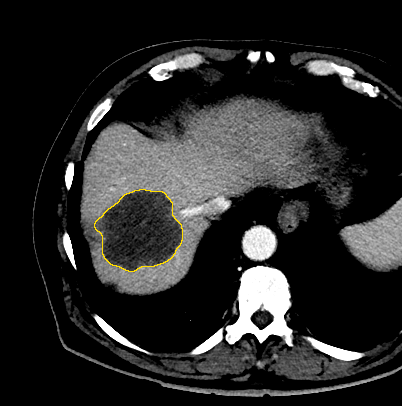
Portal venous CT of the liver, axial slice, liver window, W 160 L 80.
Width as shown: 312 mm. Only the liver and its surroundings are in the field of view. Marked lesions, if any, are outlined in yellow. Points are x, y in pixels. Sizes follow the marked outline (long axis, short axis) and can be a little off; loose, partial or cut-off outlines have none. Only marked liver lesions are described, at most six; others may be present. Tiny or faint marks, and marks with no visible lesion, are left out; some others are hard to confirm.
On this image: Hypoattenuating mass in the right liver lobe, about 6.8 x 6.4 cm. Its attenuation is about 25 HU; the adjacent liver is about 90 HU. It is well defined.
IMPRESSION: Hypoattenuating mass in the right liver lobe, 6.8 cm on this slice.